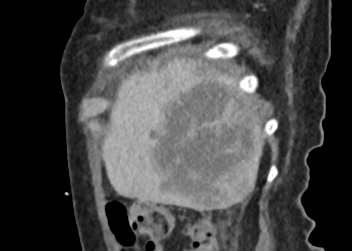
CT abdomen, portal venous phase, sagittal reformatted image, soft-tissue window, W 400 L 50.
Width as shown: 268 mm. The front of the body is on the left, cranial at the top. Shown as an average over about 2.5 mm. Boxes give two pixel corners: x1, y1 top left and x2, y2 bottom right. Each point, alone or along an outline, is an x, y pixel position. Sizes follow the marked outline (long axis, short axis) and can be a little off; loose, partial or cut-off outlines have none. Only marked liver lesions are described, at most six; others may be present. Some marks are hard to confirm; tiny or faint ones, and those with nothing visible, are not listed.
{"findings": "One marked liver lesion appears as at least two separate parts on this plane. (1a) 10.2 x 8.4 cm hypoattenuating part in the right lobe, outline 203,80 226,85 240,100 262,102 266,109 264,115 257,117 253,123 255,147 234,177 230,200 216,208 204,208 178,193 162,191 162,177 154,170 150,159 150,133 163,121 163,106. (1b) Hypoattenuating part, 1.2 x 0.9 cm, in the right lobe, outline 197,66 208,67 207,73 203,76 196,75 195,68.", "appearance": "Part 1a is hypoattenuating to the liver parenchyma by about 60 HU (50 versus 110 HU). It is partially enhancing, ranging from about 30 to 90 HU."}